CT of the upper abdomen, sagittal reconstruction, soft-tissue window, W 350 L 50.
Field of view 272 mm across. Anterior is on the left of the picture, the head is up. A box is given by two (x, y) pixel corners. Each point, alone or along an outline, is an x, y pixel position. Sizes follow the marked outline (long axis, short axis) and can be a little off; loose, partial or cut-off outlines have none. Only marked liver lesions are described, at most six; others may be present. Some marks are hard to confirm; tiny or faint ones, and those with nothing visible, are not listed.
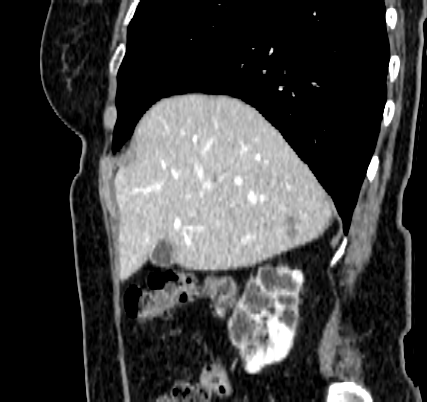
Description: Hypoattenuating focal lesion in the right liver lobe, posteriorly, about 14 by 7 mm. Its attenuation is about 70 HU; the adjacent liver is about 130 HU. Its margin is well defined. Outline: (288, 217) (295, 217) (295, 238) (288, 238) (286, 225).
IMPRESSION: Hypoattenuating focal lesion in the right liver lobe, 1.4 cm on this plane.